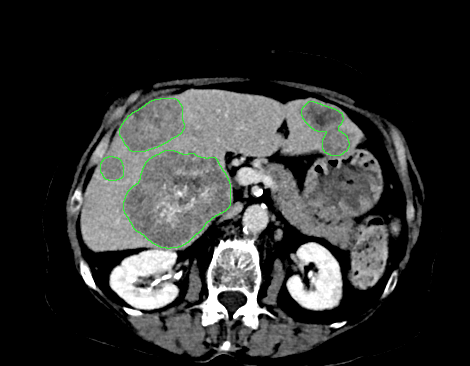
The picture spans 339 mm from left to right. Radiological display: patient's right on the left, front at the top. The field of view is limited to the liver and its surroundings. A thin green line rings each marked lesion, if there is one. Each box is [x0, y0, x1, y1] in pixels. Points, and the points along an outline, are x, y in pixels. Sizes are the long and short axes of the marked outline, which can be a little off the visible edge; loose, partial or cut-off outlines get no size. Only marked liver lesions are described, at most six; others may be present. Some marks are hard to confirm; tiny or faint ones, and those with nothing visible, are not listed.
Liver CT, axial image, narrow liver window (level 80, width 200 HU).
Findings: This slice shows four marked areas, which belong to two liver lesions. (1a) 7.8 x 6.8 cm hypoattenuating part in the liver, at (177, 194). (1b) Ovoid hypoattenuating part, 4.9 x 3.1 cm, in the liver, at (160, 120). (2) Hypoattenuating lesion in the left hepatic lobe, 4.4 x 2.2 cm overall, at (321, 118). (1c) Round hypoattenuating part, 1.8 x 1.6 cm, in the right lobe, at (112, 169). Part 1a measures about 80 HU against about 105 HU in the liver around it. Its attenuation is heterogeneous, from about 60 to 115 HU.
IMPRESSION: Multiple liver lesions in both lobes, up to 7.8 cm here. All are hypoattenuating to the liver.